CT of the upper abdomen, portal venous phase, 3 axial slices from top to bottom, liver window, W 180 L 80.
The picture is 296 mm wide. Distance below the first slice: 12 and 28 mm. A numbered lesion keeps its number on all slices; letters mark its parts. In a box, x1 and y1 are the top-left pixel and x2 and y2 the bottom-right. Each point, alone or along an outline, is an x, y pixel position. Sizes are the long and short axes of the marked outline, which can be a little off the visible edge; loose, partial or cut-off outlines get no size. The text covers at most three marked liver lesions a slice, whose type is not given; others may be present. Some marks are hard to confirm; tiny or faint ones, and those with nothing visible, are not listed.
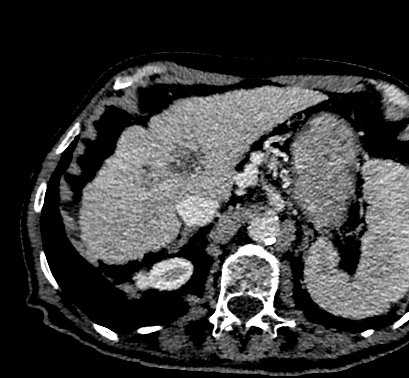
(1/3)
This slice shows two marked liver lesions. (1) Hypoattenuating lesion in the liver, at (183, 157). (2) Hypoattenuating lesion in the right hepatic lobe, at (146, 168). Lesion 1 measures about 65 HU against about 95 HU in the liver around it.
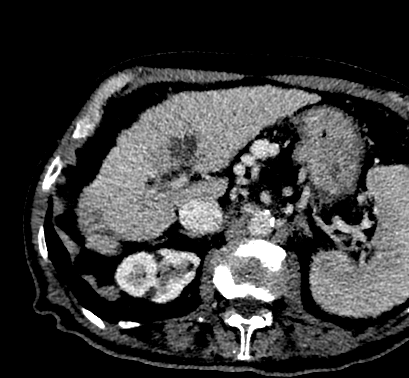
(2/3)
Two marked liver lesions are seen on this slice. (1) 2.6 x 2.5 cm round poorly enhancing, hypoattenuating lesion in the liver, within x1=167 y1=134 x2=197 y2=167. (3) Hypoattenuating lesion in the right lobe, at (99, 214). Lesion 1 measures about 45 HU against about 95 HU in the liver around it.
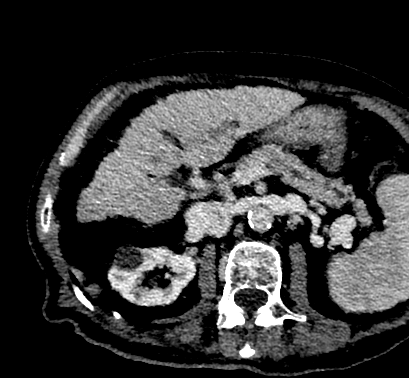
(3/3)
(4) A hypoattenuating lesion is seen in the left hepatic lobe. Its attenuation is about 65 HU; the adjacent liver is about 100 HU. Position: (231, 125).
Summary: The scan holds four marked liver lesions in both lobes.